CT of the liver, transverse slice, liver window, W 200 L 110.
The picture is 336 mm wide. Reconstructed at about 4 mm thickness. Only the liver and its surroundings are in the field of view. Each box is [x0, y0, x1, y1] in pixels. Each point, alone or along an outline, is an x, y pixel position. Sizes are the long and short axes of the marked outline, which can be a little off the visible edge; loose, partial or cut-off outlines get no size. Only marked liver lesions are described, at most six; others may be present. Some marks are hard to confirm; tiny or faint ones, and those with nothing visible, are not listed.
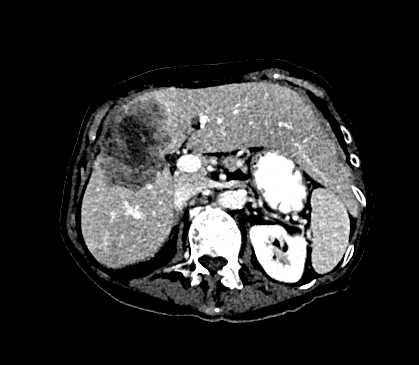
- Findings: This slice shows a hypoattenuating mass mainly in the right lobe, about 7.8 x 5.6 cm.
- Appearance: It measures about 75 HU against about 140 HU in the liver around it. It is heterogeneous, ranging from about 30 to 110 HU.
- Position: It lies within [99, 100, 170, 190].
- Impression: Hypoattenuating mass mainly in the right lobe, up to 7.8 cm here.